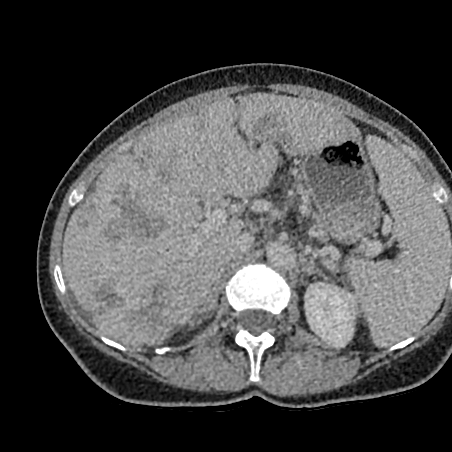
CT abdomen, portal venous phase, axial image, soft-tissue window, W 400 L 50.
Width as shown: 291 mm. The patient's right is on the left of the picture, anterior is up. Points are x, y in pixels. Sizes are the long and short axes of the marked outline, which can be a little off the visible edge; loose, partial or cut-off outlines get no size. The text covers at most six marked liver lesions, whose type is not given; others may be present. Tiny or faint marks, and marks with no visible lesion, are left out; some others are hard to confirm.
There are at least five marked areas on this slice; they are parts of at least three liver lesions. (1a) 41 by 33 mm hypoattenuating part in the right hepatic lobe, at (134, 216). (2a) Hypoattenuating part in the right hepatic lobe, at (153, 312). (3) Hypoattenuating mass, in the left lobe, at (271, 128). (2b) 24 by 18 mm ovoid hypoattenuating, poorly enhancing part in the right lobe, at (104, 292). (1b) Hypoattenuating part, 12 by 10 mm, in the liver, at (164, 174). Part 1a's attenuation is about 60 HU; the adjacent liver is about 95 HU. It enhances only in part, measuring from about 30 to 95 HU.